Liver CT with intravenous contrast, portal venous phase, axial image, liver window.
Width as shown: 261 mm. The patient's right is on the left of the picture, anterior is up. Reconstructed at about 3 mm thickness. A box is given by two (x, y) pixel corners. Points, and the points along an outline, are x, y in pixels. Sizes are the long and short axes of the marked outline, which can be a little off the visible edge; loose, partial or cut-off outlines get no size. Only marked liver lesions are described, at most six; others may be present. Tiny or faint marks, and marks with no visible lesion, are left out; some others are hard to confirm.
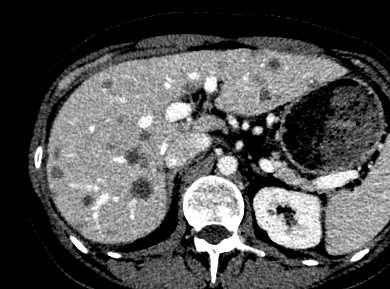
On this image: Nine marked liver lesions are seen on this slice. (1) 16 by 14 mm hypoattenuating, poorly enhancing lesion in the right liver lobe, toward the back, outline (139, 178) (146, 179) (152, 186) (152, 192) (147, 198) (137, 198) (133, 196) (130, 191) (132, 183). (2) 17 by 11 mm hypoattenuating focal lesion in the right liver lobe, outline (134, 148) (139, 149) (149, 157) (148, 162) (144, 166) (138, 163) (130, 163) (126, 159) (125, 152). (3) 9 mm hypoattenuating lesion in the right hepatic lobe, outline (53, 167) (60, 168) (63, 175) (59, 178) (52, 177) (50, 172). (4) Hypoattenuating focal lesion, 9 mm, in the left hepatic lobe, outline (262, 89) (266, 89) (269, 92) (271, 97) (269, 100) (262, 101) (260, 99) (260, 92). (5) Hypoattenuating focal lesion, 9 mm, in the left liver lobe, outline (271, 59) (277, 59) (279, 62) (280, 65) (275, 70) (268, 67) (268, 62). (6) Hypoattenuating focal lesion, 8 mm, in the right hepatic lobe, posteriorly, outline (86, 195) (91, 196) (93, 199) (92, 203) (89, 205) (85, 205) (82, 201) (83, 197). Lesions 3 and 6 are too small to characterize. Lesion 1's attenuation is about 50 HU; the adjacent liver is about 125 HU. Its margin is well defined.
IMPRESSION: Multiple liver lesions in both lobes, up to 1.7 cm here. All are hypoattenuating to the liver.